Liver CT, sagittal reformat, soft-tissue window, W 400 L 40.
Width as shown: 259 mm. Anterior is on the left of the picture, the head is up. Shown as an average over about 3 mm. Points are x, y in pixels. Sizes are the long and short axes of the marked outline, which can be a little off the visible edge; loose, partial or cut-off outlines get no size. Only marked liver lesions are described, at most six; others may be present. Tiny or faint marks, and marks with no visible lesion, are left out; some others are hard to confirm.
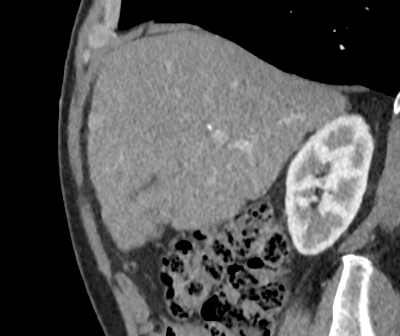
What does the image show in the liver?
A round hyperattenuating lesion is seen in the liver, subcapsular; it measures about 1.1 x 1.0 cm on this plane.
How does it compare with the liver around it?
It measures about 95 HU against about 65 HU in the liver around it.
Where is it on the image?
It lies at (96, 119).